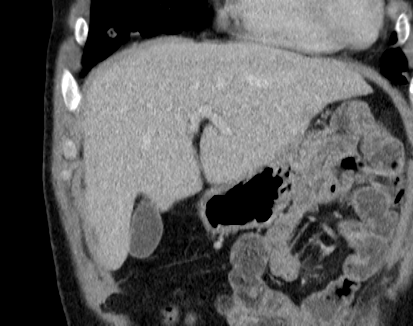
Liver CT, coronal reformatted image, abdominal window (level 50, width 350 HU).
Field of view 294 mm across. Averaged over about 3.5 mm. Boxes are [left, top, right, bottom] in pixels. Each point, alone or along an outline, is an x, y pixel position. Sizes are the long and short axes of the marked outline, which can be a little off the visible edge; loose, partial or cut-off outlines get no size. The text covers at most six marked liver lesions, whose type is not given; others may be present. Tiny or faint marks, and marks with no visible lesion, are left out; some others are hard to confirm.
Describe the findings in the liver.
A hypoattenuating focal lesion is seen in the left lobe, subcapsular.
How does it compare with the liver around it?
It measures about 70 HU against about 100 HU in the liver around it.
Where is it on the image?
Location on the image: (307, 112).